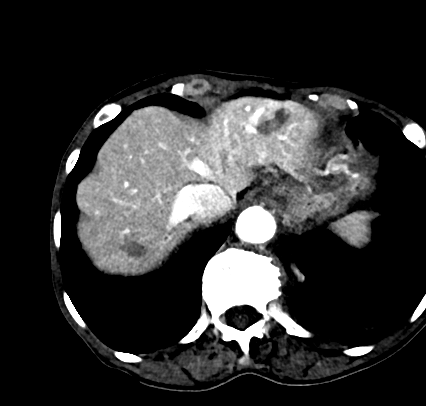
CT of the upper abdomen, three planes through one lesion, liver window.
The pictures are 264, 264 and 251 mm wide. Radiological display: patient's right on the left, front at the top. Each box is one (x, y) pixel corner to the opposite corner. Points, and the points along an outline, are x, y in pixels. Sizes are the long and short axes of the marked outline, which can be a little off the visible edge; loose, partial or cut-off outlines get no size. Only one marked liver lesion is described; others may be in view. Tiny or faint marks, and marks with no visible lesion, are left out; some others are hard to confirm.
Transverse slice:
There is an oval hypoattenuating focal lesion in the left liver lobe, measuring about 21 x 11 mm. It measures about 85 HU against about 135 HU in the liver around it. Position: (257, 109) to (286, 134).
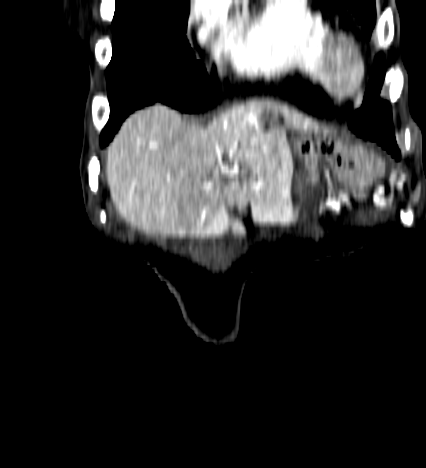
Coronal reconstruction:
16 x 14 mm. Location on the image: (259, 109) to (284, 132).
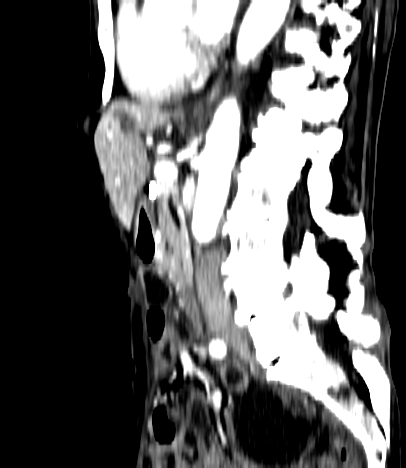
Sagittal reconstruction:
16 x 11 mm. Its bounding box is (114, 109) to (134, 132).
IMPRESSION: The lesion spans 19 mm transverse, 16 mm anteroposterior and 15 mm craniocaudal, volume about 1.7 mL.